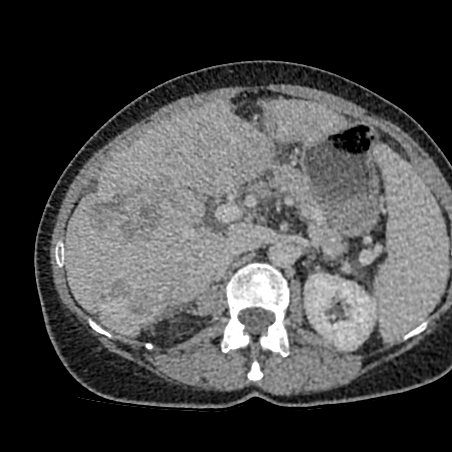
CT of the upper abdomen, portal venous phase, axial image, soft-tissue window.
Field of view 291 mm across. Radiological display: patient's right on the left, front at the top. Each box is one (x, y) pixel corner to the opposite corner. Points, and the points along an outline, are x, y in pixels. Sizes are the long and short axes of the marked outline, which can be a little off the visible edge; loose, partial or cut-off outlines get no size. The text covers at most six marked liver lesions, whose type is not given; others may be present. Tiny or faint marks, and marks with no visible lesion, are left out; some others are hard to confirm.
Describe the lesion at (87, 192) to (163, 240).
Hypoattenuating mass lesion in the right hepatic lobe, about 5.0 x 3.0 cm. It is hypoattenuating to the liver parenchyma by about 25 HU (65 versus 90 HU). It is partially enhancing, ranging from about 30 to 95 HU.
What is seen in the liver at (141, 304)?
Lobulated hypoattenuating lesion in the right hepatic lobe. Its attenuation is about 70 HU; the adjacent liver is about 95 HU. It may consist of adjoining lesions.